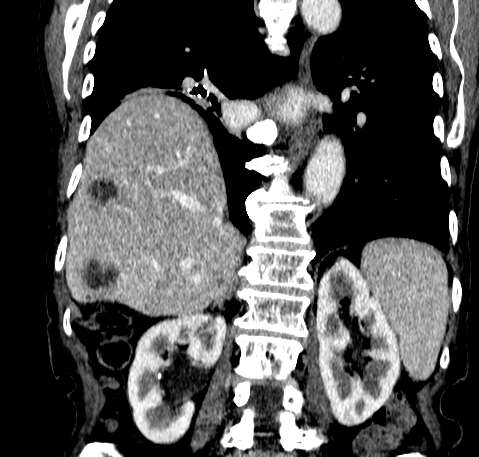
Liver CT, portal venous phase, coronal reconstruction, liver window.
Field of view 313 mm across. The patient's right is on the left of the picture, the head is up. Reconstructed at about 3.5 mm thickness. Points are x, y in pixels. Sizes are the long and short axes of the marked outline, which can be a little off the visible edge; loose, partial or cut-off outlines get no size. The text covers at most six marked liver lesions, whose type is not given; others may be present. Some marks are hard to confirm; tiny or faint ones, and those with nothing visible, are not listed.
FINDINGS: This plane shows two marked liver lesions. (1) 24 by 20 mm poorly enhancing, hypoattenuating lesion in the right liver lobe, at (96, 276). (2) 22 by 20 mm hypoattenuating lesion in the right lobe, at (101, 191). Lesion 1's attenuation is about 40 HU; the adjacent liver is about 100 HU.
Summary: Two liver lesions in the right lobe, the largest 2.4 cm on this plane.